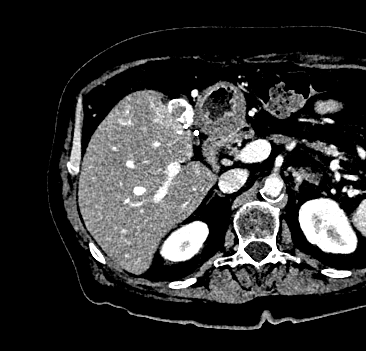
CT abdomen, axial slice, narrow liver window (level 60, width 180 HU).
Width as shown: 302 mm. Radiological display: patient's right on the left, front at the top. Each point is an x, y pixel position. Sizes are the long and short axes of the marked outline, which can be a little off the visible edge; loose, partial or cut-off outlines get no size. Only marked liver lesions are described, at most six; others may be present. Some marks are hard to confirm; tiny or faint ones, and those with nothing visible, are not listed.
Description: A lesion is seen in the liver. A markedly hyperattenuating focus of over 300 HU lies within it. It lies at (179, 109).
Impression: Lesion in the liver on this slice.